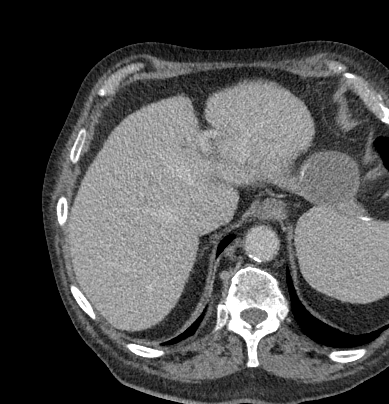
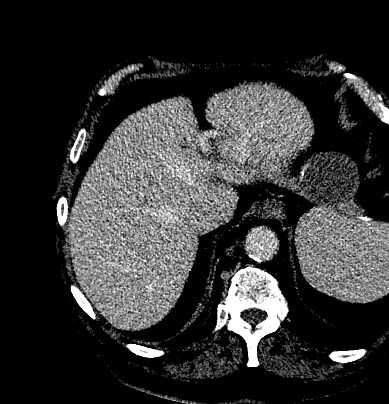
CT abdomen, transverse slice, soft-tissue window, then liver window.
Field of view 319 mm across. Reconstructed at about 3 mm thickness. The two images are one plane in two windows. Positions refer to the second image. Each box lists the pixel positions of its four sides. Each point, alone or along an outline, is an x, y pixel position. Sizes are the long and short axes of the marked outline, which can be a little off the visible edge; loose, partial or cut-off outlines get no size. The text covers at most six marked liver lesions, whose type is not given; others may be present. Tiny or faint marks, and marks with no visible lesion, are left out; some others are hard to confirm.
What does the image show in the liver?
Hypoattenuating lesion in the left hepatic lobe, about 52 by 46 mm.
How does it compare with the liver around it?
Its attenuation is about 45 HU; the adjacent liver is about 100 HU.
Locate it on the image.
It lies within left=299, top=152, right=358, bottom=206.